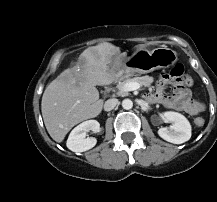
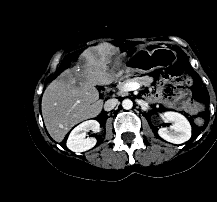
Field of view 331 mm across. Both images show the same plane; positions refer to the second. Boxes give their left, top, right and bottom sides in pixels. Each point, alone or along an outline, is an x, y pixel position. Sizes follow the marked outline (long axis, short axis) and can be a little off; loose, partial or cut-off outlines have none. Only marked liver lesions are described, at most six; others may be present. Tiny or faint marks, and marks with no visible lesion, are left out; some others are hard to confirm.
Portal venous CT of the liver, axial slice, shown in an abdominal window and a narrow liver window.
FINDINGS: This slice shows three marked areas that join into one lesion outside it. (1a) 50 x 33 mm hypoattenuating part mostly in the right hepatic lobe, within left=60, top=56, right=87, bottom=87. (1b) 41 x 33 mm hypoattenuating, poorly enhancing part mainly in the left lobe, within left=104, top=49, right=126, bottom=75. (1c) Hypoattenuating part, in the liver, at (96, 55). Part 1a measures about 65 HU against about 85 HU in the liver around it.